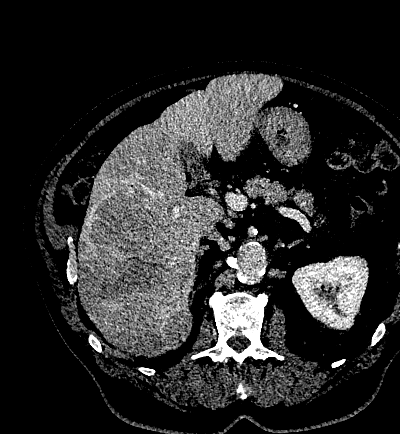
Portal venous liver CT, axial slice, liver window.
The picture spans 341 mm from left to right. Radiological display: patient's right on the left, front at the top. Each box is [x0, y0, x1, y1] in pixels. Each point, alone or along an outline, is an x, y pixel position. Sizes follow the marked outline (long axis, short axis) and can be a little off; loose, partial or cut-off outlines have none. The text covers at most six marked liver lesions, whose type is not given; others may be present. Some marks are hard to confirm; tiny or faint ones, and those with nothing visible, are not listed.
On this image: This slice shows a faintly hypoattenuating lesion mainly in the right lobe, subcapsular, about 142 x 84 mm. Its attenuation is about 80 HU; the adjacent liver is about 95 HU. Location on the image: [84, 193, 194, 354].
Impression: Faintly hypoattenuating lesion, 14.2 cm, mainly in the right lobe.